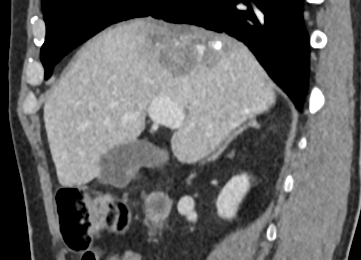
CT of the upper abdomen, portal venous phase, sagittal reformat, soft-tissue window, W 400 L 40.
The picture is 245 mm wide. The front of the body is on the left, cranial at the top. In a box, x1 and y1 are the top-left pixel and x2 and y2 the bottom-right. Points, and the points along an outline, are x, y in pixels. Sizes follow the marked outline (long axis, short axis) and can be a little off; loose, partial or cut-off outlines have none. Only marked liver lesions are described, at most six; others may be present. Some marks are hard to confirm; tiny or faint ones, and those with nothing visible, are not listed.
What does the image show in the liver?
One marked liver lesion appears as three separate parts on this plane. (1a) 45 by 39 mm hypoattenuating part in the liver, subcapsular, within x1=141 y1=22 x2=204 y2=76. (1b) Hypoattenuating part in the liver, at (211, 57). (1c) Hypoattenuating part, in the liver, at (225, 47).
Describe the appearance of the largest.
Part 1a is hypoattenuating to the liver parenchyma by about 45 HU (65 versus 110 HU). It is partially enhancing, ranging from about 35 to 95 HU.